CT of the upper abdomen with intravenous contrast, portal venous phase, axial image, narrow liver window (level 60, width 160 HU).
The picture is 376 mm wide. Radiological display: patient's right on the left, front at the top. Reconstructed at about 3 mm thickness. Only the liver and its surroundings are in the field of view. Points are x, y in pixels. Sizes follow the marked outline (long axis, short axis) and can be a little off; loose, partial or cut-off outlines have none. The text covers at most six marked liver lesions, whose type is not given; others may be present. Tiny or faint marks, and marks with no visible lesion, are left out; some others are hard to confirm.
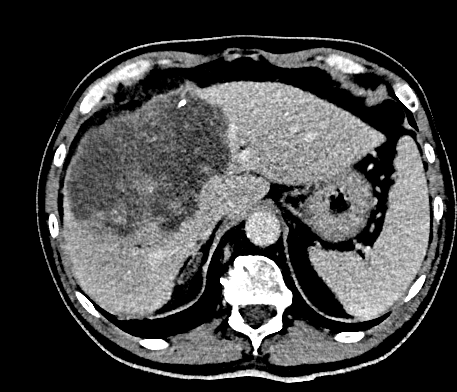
Hypoattenuating lesion mainly in the right lobe, about 15.1 x 10.4 cm. It measures about 35 HU against about 80 HU in the liver around it. It contains markedly hyperattenuating material (over 1000 HU).